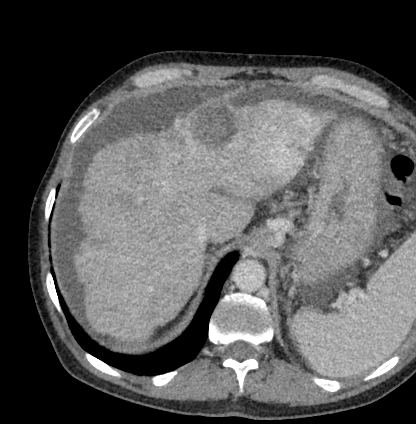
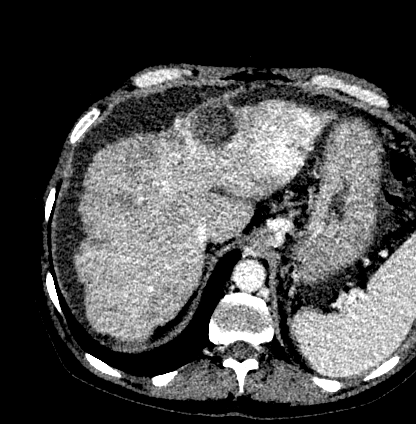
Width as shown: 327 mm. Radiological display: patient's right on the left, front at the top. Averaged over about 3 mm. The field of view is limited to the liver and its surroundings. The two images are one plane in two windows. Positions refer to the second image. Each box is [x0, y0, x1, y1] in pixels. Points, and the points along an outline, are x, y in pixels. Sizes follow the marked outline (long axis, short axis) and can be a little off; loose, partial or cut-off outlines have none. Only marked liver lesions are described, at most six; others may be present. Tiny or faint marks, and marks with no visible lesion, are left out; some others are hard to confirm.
Liver CT with intravenous contrast, portal venous phase, transverse slice, soft-tissue window, then liver window.
Rounded poorly enhancing, hypoattenuating lesion in the left lobe, about 3.7 x 3.6 cm. It measures about 40 HU against about 100 HU in the liver around it. It lies within [191, 104, 235, 148].